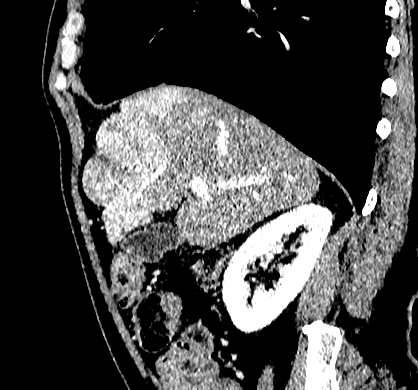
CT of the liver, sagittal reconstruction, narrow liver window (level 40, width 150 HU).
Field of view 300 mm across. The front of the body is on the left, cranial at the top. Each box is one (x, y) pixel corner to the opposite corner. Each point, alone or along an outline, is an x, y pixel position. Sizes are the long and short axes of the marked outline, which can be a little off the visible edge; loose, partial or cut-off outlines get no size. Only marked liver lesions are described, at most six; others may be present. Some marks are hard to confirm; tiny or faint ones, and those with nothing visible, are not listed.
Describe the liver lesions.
Mass lesion in the liver, about 3.6 x 3.2 cm.
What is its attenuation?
Its attenuation is heterogeneous, from about 40 to 110 HU.
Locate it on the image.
Its outline runs through 98,156 108,157 111,163 116,164 118,170 122,170 126,174 126,183 123,184 122,188 112,189 109,195 109,205 97,205 89,198 87,189 84,188 86,166 91,160 96,160.